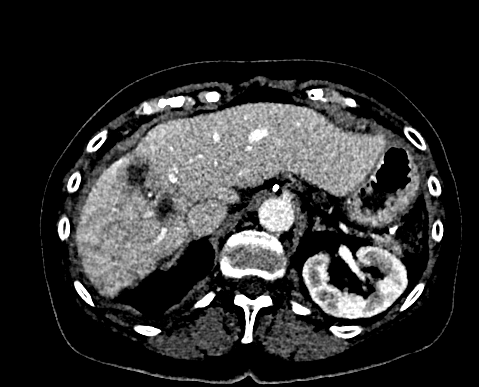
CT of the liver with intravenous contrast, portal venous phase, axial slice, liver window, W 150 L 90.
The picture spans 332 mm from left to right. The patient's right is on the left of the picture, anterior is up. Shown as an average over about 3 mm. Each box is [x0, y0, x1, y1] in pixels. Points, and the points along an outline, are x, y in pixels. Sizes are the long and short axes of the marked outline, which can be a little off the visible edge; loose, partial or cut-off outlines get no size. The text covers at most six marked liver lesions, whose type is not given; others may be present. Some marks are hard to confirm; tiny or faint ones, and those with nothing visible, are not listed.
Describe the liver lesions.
This slice shows two marked liver lesions. (1) Poorly enhancing, hypoattenuating lesion, 20 x 19 mm, in the right lobe, outline 135,158 145,162 148,166 145,181 141,186 129,185 122,177 123,170 126,165. (2) 16 x 12 mm hypoattenuating lesion in the right lobe, outline 162,198 169,199 173,208 172,213 166,219 161,219 157,213 157,205.
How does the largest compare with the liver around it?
Lesion 1 measures about 40 HU against about 105 HU in the liver around it.